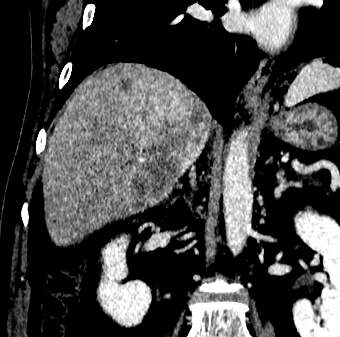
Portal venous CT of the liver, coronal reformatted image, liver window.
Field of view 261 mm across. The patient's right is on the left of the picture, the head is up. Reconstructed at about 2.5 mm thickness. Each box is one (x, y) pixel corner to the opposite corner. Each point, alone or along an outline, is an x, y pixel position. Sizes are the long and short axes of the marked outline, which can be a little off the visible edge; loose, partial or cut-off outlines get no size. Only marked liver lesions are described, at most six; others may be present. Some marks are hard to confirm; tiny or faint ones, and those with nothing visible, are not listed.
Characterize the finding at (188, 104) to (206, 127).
Hypoattenuating lesion in the liver, about 19 x 14 mm. It is hypoattenuating to the liver parenchyma by about 30 HU (60 versus 90 HU).
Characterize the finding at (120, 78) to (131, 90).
Round hypoattenuating, poorly enhancing lesion in the right lobe, about 10 x 10 mm. Its attenuation is about 50 HU; the adjacent liver is about 90 HU.
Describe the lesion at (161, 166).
Large hypoattenuating lesion mostly in the right hepatic lobe. It measures about 65 HU against about 90 HU in the liver around it.